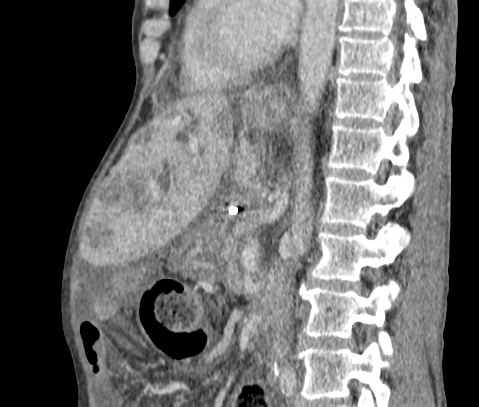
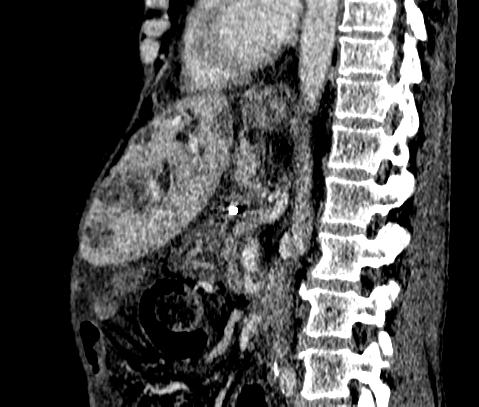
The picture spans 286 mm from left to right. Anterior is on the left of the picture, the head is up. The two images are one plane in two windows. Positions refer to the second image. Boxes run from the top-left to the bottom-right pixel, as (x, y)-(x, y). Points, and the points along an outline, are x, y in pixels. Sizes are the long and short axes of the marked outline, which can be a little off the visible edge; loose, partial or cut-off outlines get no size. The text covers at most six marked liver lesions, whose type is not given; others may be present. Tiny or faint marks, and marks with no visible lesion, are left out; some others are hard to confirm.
Portal venous abdominal CT, sagittal reformat, shown in an abdominal window and a narrow liver window.
{"findings": "Four focal liver lesions are marked on this plane. (1) 33 by 26 mm hypoattenuating, poorly enhancing mass in the left liver lobe, within (98, 169)-(152, 211). (2) Hypoattenuating focal lesion, in the left hepatic lobe, at (103, 233). (3) Oval hypoattenuating, poorly enhancing lesion, 18 by 12 mm, in the left hepatic lobe, within (212, 107)-(232, 136). (4) Poorly enhancing, hypoattenuating lesion, 18 by 10 mm, in the left lobe, subcapsular, within (133, 122)-(153, 146).", "appearance": "Lesion 1 measures about 55 HU against about 100 HU in the liver around it.", "impression": "Multiple liver lesions in the left lobe. All are hypoattenuating to the liver."}